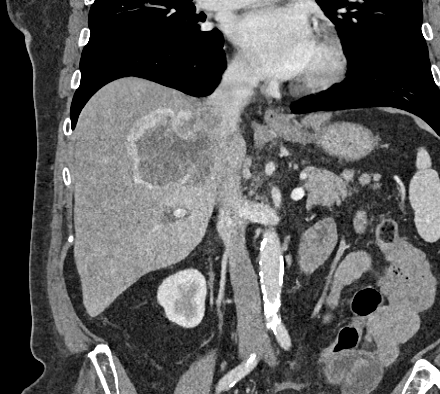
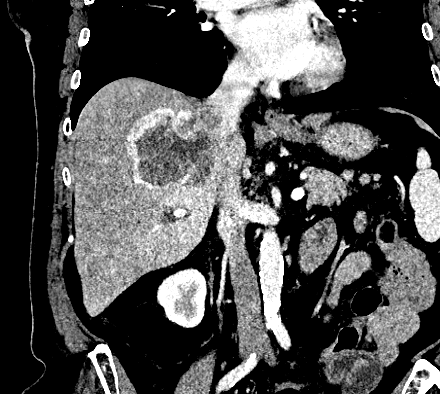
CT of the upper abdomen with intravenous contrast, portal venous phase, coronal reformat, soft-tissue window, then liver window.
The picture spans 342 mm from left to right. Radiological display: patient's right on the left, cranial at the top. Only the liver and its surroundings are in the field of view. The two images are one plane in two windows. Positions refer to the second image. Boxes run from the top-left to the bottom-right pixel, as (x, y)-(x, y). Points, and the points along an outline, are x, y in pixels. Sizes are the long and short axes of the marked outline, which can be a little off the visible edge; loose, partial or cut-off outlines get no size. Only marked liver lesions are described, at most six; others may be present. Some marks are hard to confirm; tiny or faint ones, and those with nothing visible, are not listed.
Description: A large heterogeneously enhancing mass is seen mainly in the right lobe. It enhances only in part, measuring from about 15 to 120 HU. It lies at (173, 148).
Impression: Large heterogeneously enhancing mass mainly in the right lobe.